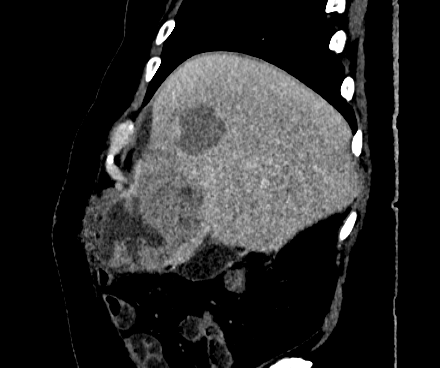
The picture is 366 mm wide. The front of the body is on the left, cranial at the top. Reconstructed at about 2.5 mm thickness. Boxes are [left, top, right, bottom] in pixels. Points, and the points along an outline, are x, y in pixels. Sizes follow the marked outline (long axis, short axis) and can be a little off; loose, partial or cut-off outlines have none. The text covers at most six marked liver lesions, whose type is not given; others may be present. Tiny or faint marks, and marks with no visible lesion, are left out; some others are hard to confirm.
Portal venous CT of the liver, sagittal reformat, liver window, W 200 L 90.
This plane shows two marked areas that join into one lesion outside it. (1a) Large lobulated hypoattenuating part in the right liver lobe, at (148, 233). (1b) Round hypoattenuating part, 45 by 39 mm, in the right lobe, outline 198,105 206,105 213,108 216,117 221,120 223,123 224,132 220,137 219,141 214,146 207,148 202,153 199,154 187,154 179,146 177,142 181,131 179,117 180,114 185,109. Part 1a's attenuation is about 70 HU; the adjacent liver is about 95 HU. It enhances only in part, measuring from about 25 to 95 HU. Its outline is notched, as when neighboring lesions touch.